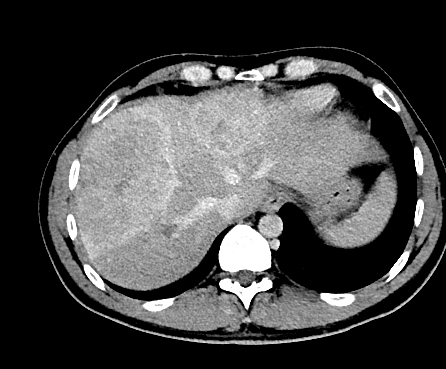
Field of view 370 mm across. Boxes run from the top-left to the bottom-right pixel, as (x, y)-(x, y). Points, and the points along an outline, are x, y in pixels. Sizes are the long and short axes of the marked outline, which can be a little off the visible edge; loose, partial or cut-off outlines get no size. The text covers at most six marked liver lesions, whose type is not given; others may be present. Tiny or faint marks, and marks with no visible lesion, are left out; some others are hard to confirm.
CT of the upper abdomen, portal venous phase, transverse slice, narrow liver window (level 50, width 200 HU).
{"findings": "At least three marked liver lesions are seen on this slice. (1) Ovoid almost isoattenuating mass, 11.6 x 7.4 cm, mostly in the right hepatic lobe, within (79, 109)-(170, 241). (2) Nearly isoattenuating lesion, mostly in the left hepatic lobe, at (239, 115). (3) Hypoattenuating lesion, 1.3 x 1.1 cm, in the right hepatic lobe, within (162, 223)-(176, 236).", "appearance": "Lesion 1 measures about 85 HU against about 80 HU in the liver around it.", "impression": "Multiple liver lesions in both lobes, up to 11.6 cm here."}